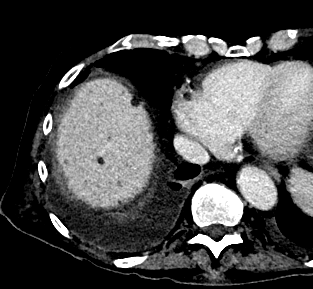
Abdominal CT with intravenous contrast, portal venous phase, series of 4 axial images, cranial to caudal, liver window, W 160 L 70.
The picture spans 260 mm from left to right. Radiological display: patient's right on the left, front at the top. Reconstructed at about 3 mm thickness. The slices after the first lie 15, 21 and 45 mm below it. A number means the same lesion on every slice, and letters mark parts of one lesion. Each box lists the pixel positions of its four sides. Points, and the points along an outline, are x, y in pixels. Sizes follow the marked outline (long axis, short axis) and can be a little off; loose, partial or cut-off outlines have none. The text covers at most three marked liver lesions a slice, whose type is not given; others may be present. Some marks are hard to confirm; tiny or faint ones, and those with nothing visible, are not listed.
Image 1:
Three marked liver lesions are seen on this slice. (1) Hypoattenuating lesion, 9 mm, in the liver, within left=131, top=96, right=141, bottom=106. (2) Hypoattenuating focal lesion, 7 mm, in the right liver lobe, within left=97, top=157, right=103, bottom=164. (3) Hypoattenuating lesion, 3 mm, in the right hepatic lobe, within left=118, top=182, right=120, bottom=184. All are too small to characterize.
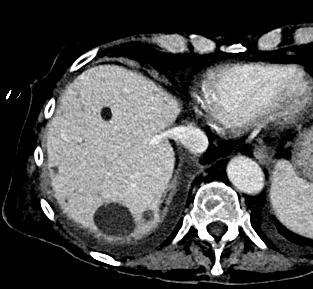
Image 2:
There are four marked areas on this slice; they are parts of three liver lesions. (4a) Hypoattenuating part, 36 by 29 mm, in the right hepatic lobe, toward the back, within left=94, top=203, right=136, bottom=237. (5) 12 by 9 mm hypoattenuating focal lesion in the right lobe, within left=101, top=107, right=111, bottom=120. (4b) Round hypoattenuating part, 10 by 9 mm, in the right liver lobe, toward the back, within left=143, top=211, right=152, bottom=221. Part 4a's attenuation is about 20 HU; the adjacent liver is about 95 HU. It is well circumscribed.
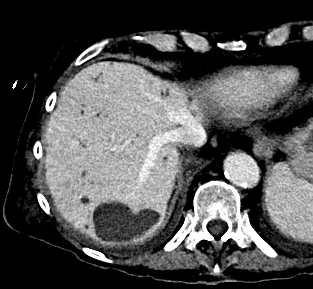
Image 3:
This slice shows at least three marked liver lesions. (4) Hypoattenuating mass, 55 by 34 mm, in the right hepatic lobe, toward the back, within left=94, top=202, right=159, bottom=241. (6) Hypoattenuating lesion, 6 mm, in the right liver lobe, posteriorly, within left=82, top=197, right=88, bottom=203. (7) 4 mm hypoattenuating lesion in the liver, within left=163, top=156, right=167, bottom=160. Lesion 7 is too small to characterize. Lesion 4 measures about 25 HU against about 100 HU in the liver around it. Its margin is well defined.
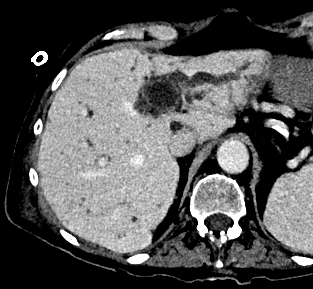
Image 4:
This slice shows at least three marked liver lesions. (8) Large hypoattenuating lesion, in the liver, at (175, 89). (9) Rounded hypoattenuating lesion, 11 by 10 mm, in the liver, within left=170, top=121, right=182, bottom=132. (10) Hypoattenuating focal lesion, 5 mm, in the right liver lobe, posteriorly, within left=131, top=217, right=136, bottom=221. Lesion 10 is too small to characterize.
IMPRESSION: The scan holds more than 15 marked liver lesions.